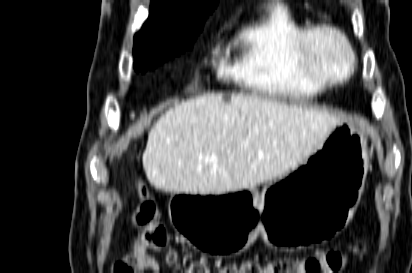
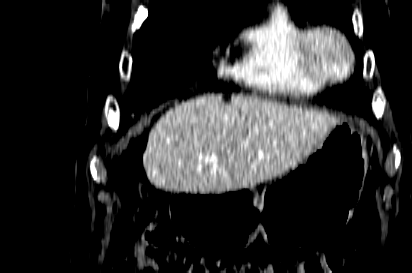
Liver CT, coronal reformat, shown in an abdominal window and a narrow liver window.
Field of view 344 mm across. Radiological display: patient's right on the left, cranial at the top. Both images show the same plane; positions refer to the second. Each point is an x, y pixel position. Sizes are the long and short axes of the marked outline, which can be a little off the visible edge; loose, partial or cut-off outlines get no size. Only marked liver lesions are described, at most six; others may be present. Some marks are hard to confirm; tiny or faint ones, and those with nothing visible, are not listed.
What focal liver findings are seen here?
A hypoattenuating focal lesion is seen in the liver; it measures about 0.6 cm on this plane.
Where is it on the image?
Position: (226, 98).